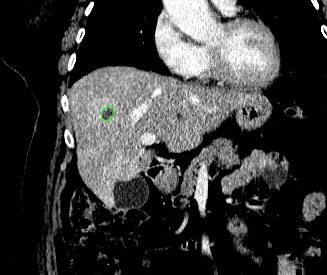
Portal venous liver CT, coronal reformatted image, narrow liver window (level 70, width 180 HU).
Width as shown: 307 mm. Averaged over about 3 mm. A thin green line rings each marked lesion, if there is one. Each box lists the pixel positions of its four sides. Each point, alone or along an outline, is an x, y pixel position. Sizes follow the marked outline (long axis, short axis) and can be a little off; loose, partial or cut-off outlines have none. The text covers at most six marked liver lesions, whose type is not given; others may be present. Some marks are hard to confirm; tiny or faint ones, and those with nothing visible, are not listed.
FINDINGS: Hypoattenuating focal lesion in the right hepatic lobe, about 12 x 10 mm. Its attenuation is about 40 HU; the adjacent liver is about 100 HU. Its margin is well defined.
Summary: Hypoattenuating focal lesion, 1.2 cm, in the right hepatic lobe.